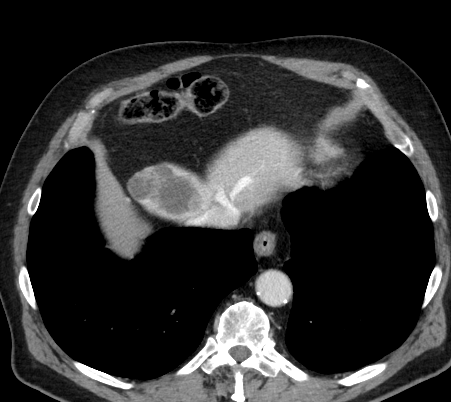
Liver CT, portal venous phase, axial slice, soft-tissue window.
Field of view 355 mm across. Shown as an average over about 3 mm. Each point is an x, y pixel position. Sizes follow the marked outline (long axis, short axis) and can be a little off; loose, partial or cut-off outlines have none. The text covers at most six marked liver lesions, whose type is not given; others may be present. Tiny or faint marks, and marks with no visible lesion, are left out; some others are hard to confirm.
On this image: An ovoid hypoattenuating mass is seen in the liver, subcapsular; it measures about 59 by 33 mm on this slice. It measures about 40 HU against about 135 HU in the liver around it. It is partially enhancing, ranging from about 25 to 85 HU.
Conclusion: Ovoid hypoattenuating mass in the liver, up to 5.9 cm here.